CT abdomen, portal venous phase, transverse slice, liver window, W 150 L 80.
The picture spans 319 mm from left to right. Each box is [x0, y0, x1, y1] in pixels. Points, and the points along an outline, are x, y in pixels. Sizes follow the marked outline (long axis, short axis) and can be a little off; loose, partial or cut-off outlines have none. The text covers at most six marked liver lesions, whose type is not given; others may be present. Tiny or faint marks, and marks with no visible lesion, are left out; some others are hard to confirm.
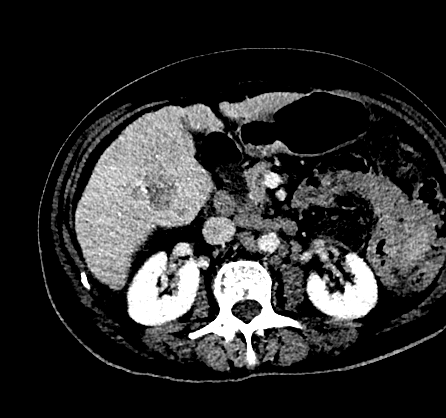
Description: Hypoattenuating mass mostly in the right hepatic lobe, about 31 x 25 mm. It measures about 85 HU against about 110 HU in the liver around it. Its outline runs through 160,175 170,177 174,181 177,191 175,200 172,205 166,209 160,210 152,207 145,198 135,195 136,191 141,191 143,189 145,178 157,177.
Impression: Hypoattenuating mass, 3.1 cm, mostly in the right hepatic lobe.